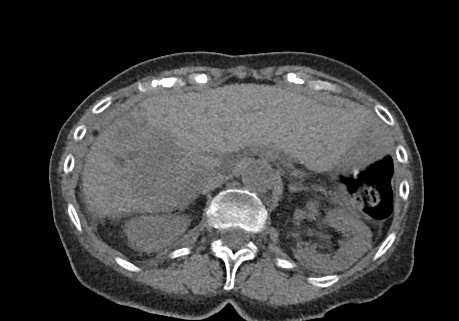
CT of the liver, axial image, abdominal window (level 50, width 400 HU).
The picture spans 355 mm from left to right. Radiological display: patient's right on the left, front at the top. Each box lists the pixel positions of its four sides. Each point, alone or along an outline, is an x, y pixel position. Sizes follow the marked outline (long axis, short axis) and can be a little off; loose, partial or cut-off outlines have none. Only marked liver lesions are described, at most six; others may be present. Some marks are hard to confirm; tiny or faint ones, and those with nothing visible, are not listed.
This slice shows a large mass lesion mainly in the right lobe. It lies at (150, 160).